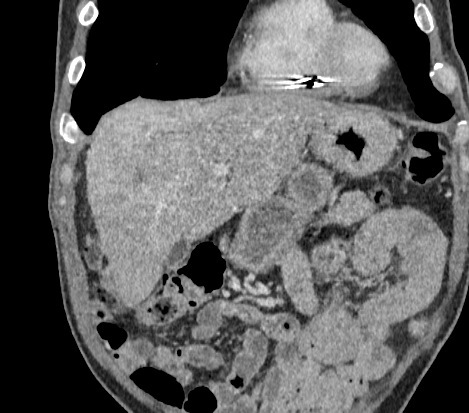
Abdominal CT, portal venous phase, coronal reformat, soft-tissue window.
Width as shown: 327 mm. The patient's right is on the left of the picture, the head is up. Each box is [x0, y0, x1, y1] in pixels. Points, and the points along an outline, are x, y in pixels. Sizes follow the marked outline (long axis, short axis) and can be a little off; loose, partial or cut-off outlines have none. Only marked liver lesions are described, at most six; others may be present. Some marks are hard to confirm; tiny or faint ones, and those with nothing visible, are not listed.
Large lesion in the liver. It shows heterogeneous contrast enhancement, from about 55 to 120 HU. Its outline is notched, as when neighboring lesions touch. Position: (148, 160).